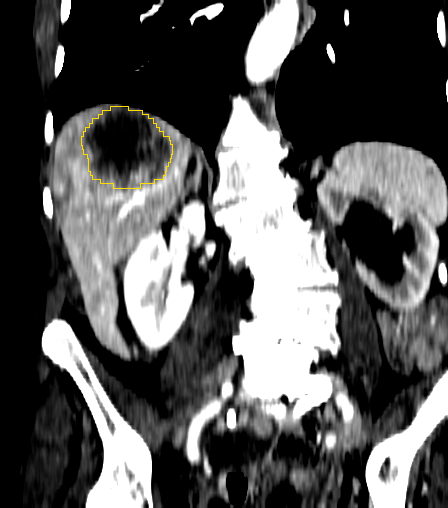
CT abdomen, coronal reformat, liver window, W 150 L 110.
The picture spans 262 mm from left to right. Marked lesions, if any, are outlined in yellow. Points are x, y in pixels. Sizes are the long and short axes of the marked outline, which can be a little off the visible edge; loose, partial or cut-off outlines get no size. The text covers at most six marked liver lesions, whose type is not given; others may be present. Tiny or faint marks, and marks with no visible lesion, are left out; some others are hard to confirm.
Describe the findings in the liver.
This plane shows a hypoattenuating lesion in the right lobe, about 53 x 48 mm.
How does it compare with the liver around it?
Its attenuation is about 50 HU; the adjacent liver is about 135 HU. Its attenuation is heterogeneous.